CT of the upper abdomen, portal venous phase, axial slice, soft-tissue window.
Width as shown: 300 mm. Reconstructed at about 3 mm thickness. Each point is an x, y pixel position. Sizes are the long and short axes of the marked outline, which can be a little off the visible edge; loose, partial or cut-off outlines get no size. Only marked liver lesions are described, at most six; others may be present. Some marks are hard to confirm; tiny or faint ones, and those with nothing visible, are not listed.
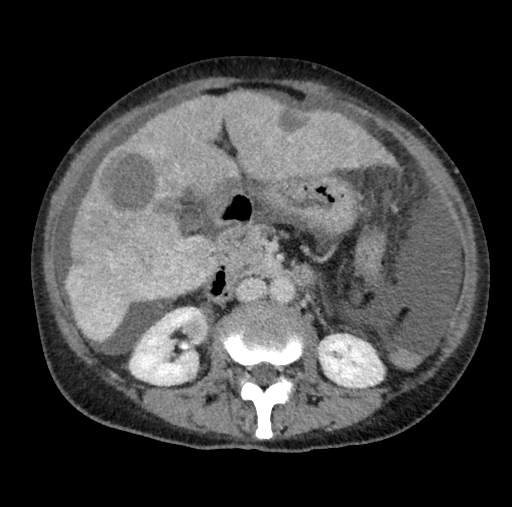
At least three marked liver lesions are seen on this slice. (1) 36 x 33 mm poorly enhancing, hypoattenuating lesion mainly in the right lobe, at (128, 180). (2) 16 x 14 mm rounded hypoattenuating lesion in the left lobe, at (291, 119). (3) Hypoattenuating focal lesion, in the liver, at (164, 207). Lesion 1 is hypoattenuating to the liver parenchyma by about 50 HU (40 versus 90 HU).